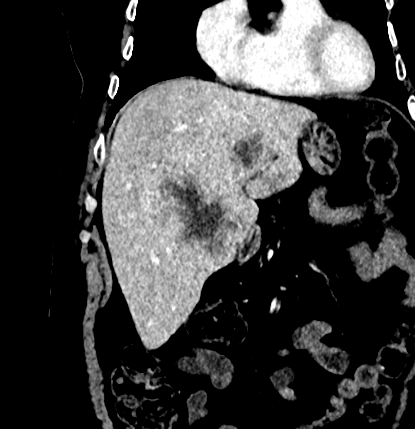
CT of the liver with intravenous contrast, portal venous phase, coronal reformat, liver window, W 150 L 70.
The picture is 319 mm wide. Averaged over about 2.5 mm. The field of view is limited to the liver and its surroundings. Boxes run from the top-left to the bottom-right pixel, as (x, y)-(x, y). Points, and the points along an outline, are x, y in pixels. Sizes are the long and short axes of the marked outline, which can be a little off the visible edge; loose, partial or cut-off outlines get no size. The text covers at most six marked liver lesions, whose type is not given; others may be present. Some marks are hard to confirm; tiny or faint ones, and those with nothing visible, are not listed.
One marked liver lesion appears as two separate parts on this plane. (1a) Lobulated hypoattenuating part, 77 by 45 mm overall, in the liver, outline (180, 172) (194, 175) (206, 197) (219, 199) (229, 215) (238, 218) (241, 222) (238, 229) (228, 231) (229, 246) (226, 255) (221, 260) (214, 258) (198, 246) (180, 245) (177, 241) (179, 227) (166, 211) (167, 201) (163, 198) (159, 186) (165, 178). (1b) Hypoattenuating part, in the left hepatic lobe, at (248, 153). Part 1a is hypoattenuating to the liver parenchyma by about 45 HU (55 versus 100 HU). It is partially enhancing, ranging from about 20 to 90 HU. It could be a cluster of lesions or two adjacent lesions that have merged.